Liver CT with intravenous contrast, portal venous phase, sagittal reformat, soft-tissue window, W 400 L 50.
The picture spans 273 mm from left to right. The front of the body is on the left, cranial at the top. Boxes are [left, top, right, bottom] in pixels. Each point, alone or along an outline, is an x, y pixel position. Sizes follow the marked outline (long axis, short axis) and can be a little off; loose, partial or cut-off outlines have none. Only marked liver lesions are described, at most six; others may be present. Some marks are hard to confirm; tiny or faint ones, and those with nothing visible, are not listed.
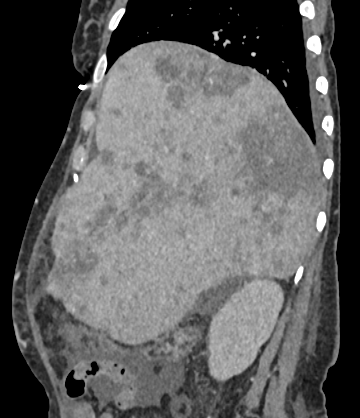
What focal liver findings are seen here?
There are 11 marked areas on this plane; they are parts of nine liver lesions. (1a) Large hypoattenuating part, in the right hepatic lobe, at (262, 156). (1b) Large hypoattenuating part, mainly in the right lobe, at (77, 262). (1c) Hypoattenuating part, 74 by 50 mm, in the right liver lobe, abutting the liver capsule, within [153, 45, 249, 111]. (2) Hypoattenuating, poorly enhancing lesion, 15 by 14 mm, in the liver, within [98, 148, 114, 165]. (3) Hypoattenuating lesion, 10 by 10 mm, in the right liver lobe, posteriorly, within [270, 260, 282, 271]. (4) Rounded hypoattenuating, poorly enhancing lesion in the liver, at (81, 308). This plane passes near its edge.
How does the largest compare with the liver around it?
Part 1a measures about 55 HU against about 95 HU in the liver around it. It enhances only in part, measuring from about 30 to 90 HU. Its outline is notched, as when neighboring lesions touch.